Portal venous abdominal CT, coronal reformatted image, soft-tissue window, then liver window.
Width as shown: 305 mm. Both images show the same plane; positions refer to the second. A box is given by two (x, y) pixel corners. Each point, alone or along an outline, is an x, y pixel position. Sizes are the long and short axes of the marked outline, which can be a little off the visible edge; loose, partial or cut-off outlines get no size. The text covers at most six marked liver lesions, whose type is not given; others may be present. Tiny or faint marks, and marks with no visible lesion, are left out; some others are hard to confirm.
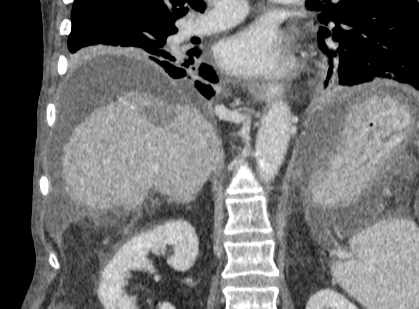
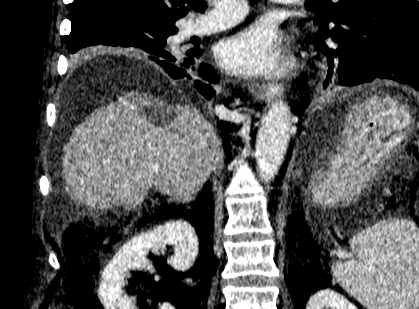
There is a hypoattenuating lesion in the right liver lobe. Its attenuation is about 60 HU; the adjacent liver is about 95 HU. It enhances only in part, measuring from about 30 to 95 HU. It could be a cluster of lesions or two adjacent lesions that have merged. It lies at (160, 114).